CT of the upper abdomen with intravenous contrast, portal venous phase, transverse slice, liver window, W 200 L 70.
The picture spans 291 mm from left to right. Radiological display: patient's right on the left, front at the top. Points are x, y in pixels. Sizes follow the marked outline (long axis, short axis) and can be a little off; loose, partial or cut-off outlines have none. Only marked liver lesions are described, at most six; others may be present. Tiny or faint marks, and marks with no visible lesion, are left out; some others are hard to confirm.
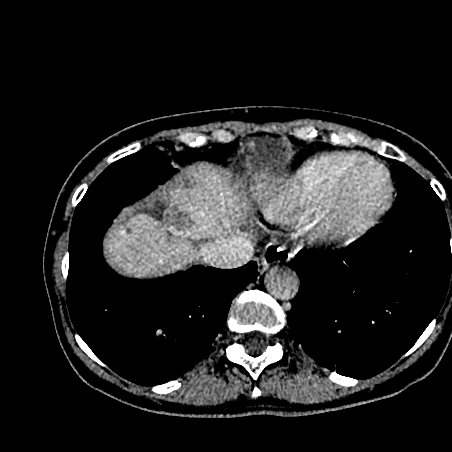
Findings: One marked liver lesion appears as two separate parts on this slice. (1a) Hypoattenuating part in the liver, at (173, 219). It is larger on the slices below. (1b) Hypoattenuating part, in the liver, at (187, 180). This slice passes near its upper end. Part 1a is hypoattenuating to the liver parenchyma by about 35 HU (60 versus 95 HU). It enhances only in part, measuring from about 10 to 85 HU.